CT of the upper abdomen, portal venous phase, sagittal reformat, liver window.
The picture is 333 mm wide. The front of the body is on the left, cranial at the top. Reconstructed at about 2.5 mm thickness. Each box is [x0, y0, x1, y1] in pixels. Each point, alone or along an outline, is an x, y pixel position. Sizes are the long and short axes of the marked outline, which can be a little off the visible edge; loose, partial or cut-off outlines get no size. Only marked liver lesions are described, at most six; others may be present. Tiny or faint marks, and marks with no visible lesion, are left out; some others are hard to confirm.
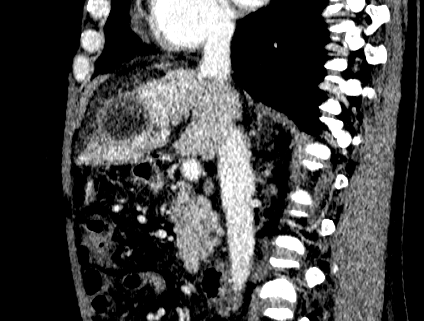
Round hypoattenuating lesion in the left liver lobe, about 40 x 37 mm. It is hypoattenuating to the liver parenchyma by about 65 HU (30 versus 95 HU). Its outline runs through 121,94 135,94 139,100 144,104 149,117 149,123 147,128 143,130 140,134 135,135 130,140 112,139 104,130 102,124 102,118 106,104 111,99 120,96.